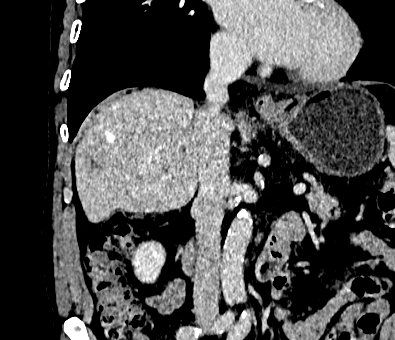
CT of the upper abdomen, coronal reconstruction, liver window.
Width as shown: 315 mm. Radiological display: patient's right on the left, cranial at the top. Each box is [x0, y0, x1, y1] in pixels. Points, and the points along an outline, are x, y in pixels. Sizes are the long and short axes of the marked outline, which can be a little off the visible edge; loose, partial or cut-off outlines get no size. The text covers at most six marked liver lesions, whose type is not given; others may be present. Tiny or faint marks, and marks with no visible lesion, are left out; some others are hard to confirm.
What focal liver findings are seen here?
A hypoattenuating focal lesion is seen in the right hepatic lobe.
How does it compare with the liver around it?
Its attenuation is about 55 HU; the adjacent liver is about 75 HU.
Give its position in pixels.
Location on the image: (91, 162).